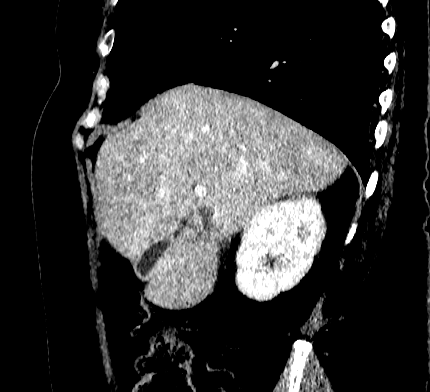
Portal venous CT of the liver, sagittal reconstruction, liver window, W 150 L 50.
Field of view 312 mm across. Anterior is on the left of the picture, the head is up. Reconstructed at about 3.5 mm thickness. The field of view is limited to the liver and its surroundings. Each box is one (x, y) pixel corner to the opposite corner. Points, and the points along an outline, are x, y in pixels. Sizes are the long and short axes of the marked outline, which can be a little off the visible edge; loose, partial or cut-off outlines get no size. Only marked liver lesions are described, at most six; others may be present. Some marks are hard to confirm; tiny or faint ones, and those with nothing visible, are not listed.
A hypoattenuating, poorly enhancing lesion is seen in the right liver lobe. It is hypoattenuating to the liver parenchyma by about 35 HU (40 versus 75 HU). Position: (207, 228).